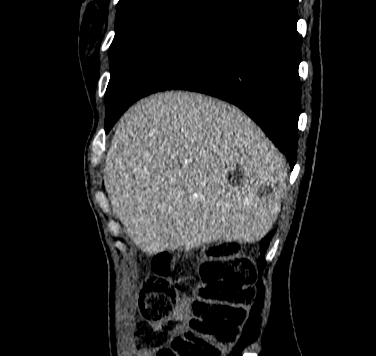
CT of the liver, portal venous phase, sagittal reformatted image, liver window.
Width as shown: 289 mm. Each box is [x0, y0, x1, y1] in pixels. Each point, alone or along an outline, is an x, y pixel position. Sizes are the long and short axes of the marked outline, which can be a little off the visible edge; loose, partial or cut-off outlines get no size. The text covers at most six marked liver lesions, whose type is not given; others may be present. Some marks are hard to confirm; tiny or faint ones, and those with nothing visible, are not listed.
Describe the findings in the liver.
This plane shows two marked liver lesions. (1) 1.7 x 1.4 cm poorly enhancing, hypoattenuating lesion in the right liver lobe, toward the back, within [227, 164, 244, 185]. (2) Rounded hypoattenuating, poorly enhancing lesion, 1.2 x 1.0 cm, in the right hepatic lobe, posteriorly, within [258, 185, 272, 197].
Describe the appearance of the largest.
Lesion 1 measures about 50 HU against about 100 HU in the liver around it.